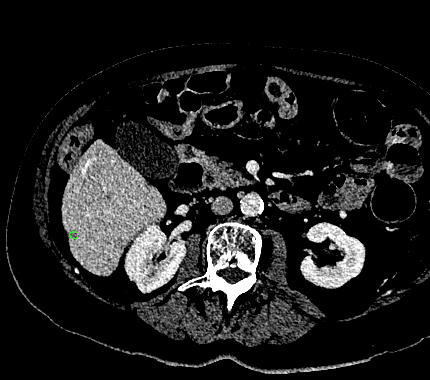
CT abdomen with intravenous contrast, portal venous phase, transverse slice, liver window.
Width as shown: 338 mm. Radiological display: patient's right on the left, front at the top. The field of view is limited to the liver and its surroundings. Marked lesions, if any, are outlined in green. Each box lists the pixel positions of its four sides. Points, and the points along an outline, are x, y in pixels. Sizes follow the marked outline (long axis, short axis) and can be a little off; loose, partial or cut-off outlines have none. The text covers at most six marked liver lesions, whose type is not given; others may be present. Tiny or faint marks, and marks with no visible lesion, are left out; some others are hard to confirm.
{"findings": "Hypoattenuating lesion in the right lobe, about 0.5 cm. At this size it is too small to characterize.", "impression": "Hypoattenuating lesion in the right lobe, up to 5 mm here."}